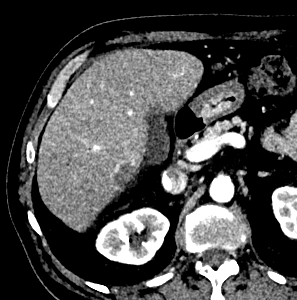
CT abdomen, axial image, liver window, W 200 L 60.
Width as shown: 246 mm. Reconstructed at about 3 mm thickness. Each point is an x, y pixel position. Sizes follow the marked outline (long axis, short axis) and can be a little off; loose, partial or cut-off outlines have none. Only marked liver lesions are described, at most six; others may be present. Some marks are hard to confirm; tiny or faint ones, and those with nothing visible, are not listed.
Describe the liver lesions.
An ovoid hypoattenuating lesion is seen in the right liver lobe. This slice passes near its lower end.
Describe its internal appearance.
It measures about 45 HU against about 75 HU in the liver around it.
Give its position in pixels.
It lies at (126, 171).